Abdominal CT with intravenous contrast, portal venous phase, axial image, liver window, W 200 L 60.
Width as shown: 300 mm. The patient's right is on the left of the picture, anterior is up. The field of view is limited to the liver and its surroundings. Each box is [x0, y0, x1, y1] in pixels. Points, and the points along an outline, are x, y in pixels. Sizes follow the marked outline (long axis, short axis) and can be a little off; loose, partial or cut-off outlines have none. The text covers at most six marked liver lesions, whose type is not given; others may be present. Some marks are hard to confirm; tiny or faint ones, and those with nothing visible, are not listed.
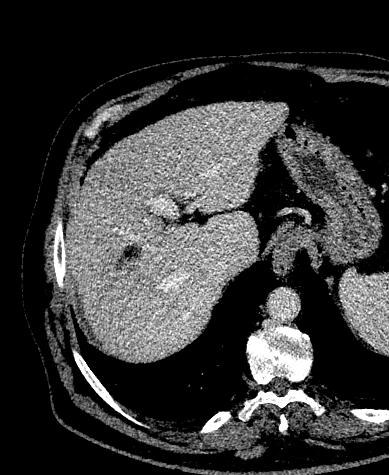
A hypoattenuating lesion is seen in the right liver lobe. It is larger on the slices above. Its attenuation is about -10 HU; the adjacent liver is about 75 HU. Location on the image: (133, 252).